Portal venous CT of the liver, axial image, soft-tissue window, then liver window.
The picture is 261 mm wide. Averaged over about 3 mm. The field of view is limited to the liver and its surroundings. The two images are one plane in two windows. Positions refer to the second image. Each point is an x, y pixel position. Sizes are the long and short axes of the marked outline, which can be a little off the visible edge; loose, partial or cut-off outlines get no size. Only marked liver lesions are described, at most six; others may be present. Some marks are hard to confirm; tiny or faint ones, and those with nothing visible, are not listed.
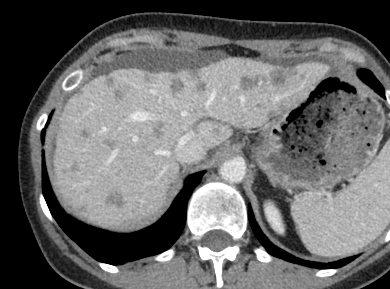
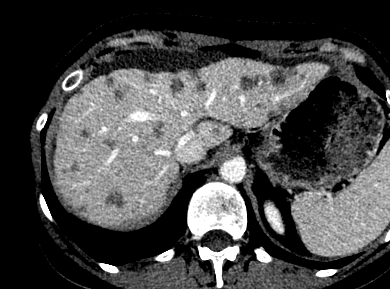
On this image: This slice shows at least nine marked liver lesions. (1) Hypoattenuating mass in the left liver lobe, at (262, 83). (2) 1.2 x 1.0 cm rounded hypoattenuating lesion in the right hepatic lobe, toward the back, at (115, 198). (3) Round hypoattenuating lesion, 1.0 x 0.9 cm, in the liver, at (177, 85). (4) 0.7 cm hypoattenuating lesion in the left liver lobe, at (201, 86). (5) Hypoattenuating focal lesion, in the liver, at (157, 131). This slice passes near its upper end. (6) 0.7 x 0.5 cm hypoattenuating focal lesion in the right hepatic lobe, anteriorly, at (118, 93). At this size, lesion 4 is too small to characterize. Lesion 1's attenuation is about 80 HU; the adjacent liver is about 125 HU.
IMPRESSION: Multiple liver lesions in both lobes. All are hypoattenuating to the liver.